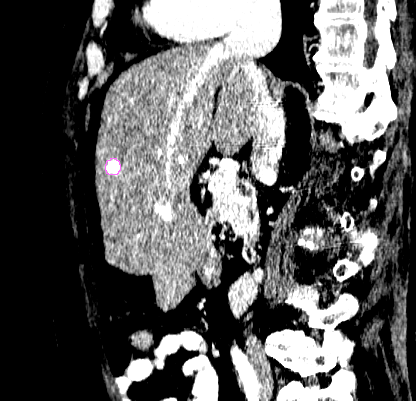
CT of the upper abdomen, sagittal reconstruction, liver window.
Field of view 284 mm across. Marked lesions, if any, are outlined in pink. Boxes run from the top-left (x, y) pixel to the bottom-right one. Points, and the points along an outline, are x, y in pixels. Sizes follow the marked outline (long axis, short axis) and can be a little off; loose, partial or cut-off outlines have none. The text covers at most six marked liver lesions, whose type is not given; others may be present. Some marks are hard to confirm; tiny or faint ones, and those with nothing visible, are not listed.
There is a rounded hyperattenuating lesion in the left hepatic lobe, measuring about 1.1 x 1.0 cm.